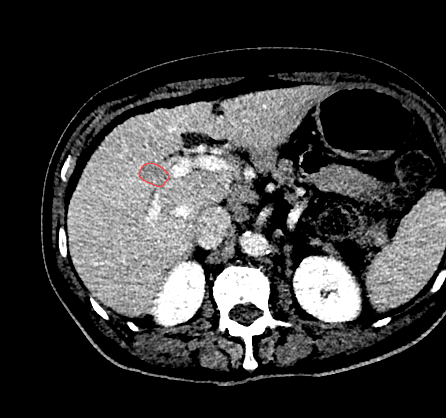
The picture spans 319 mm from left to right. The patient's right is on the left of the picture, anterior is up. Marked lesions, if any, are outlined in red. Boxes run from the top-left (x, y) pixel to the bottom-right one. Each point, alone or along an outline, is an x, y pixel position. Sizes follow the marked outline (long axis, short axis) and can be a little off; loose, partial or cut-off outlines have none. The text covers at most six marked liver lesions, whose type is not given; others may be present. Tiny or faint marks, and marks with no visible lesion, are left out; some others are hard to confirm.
Portal venous liver CT, axial slice, narrow liver window (level 80, width 150 HU).
{"findings": "A hypoattenuating focal lesion is seen in the liver; it measures about 20 by 14 mm on this slice.", "appearance": "It is hypoattenuating to the liver parenchyma by about 20 HU (90 versus 110 HU).", "impression": "Hypoattenuating focal lesion in the liver, up to 2.0 cm here."}